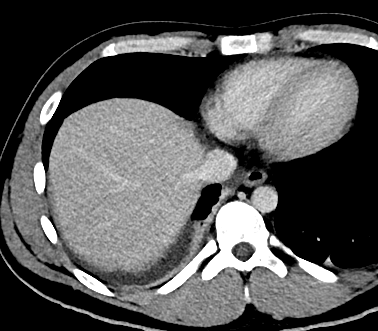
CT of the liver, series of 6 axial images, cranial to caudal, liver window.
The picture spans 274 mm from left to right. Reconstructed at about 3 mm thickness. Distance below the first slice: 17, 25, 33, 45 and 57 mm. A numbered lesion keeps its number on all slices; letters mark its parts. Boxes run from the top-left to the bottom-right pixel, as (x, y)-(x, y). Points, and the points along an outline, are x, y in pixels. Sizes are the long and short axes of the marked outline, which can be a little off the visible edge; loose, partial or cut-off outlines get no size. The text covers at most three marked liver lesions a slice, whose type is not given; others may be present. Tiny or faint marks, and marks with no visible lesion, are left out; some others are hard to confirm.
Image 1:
No marked lesion here. The liver measures about 85 HU.
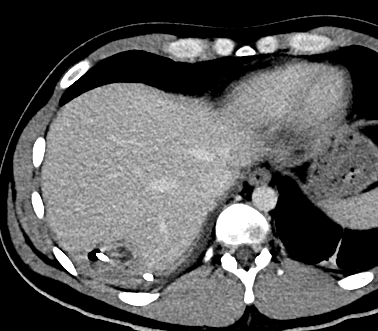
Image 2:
(1) A lobulated hypoattenuating mass is seen in the right liver lobe, posteriorly. It is hypoattenuating to the liver parenchyma by about 25 HU (50 versus 75 HU). Its attenuation is heterogeneous, from about 15 to 75 HU. Position: (124, 264).
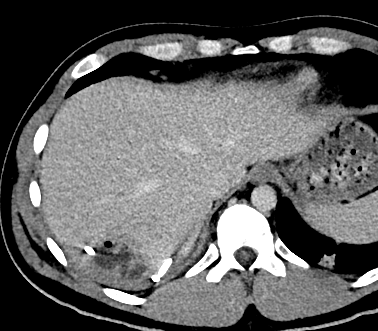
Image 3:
(1) A hypoattenuating lesion is seen in the right lobe, toward the back. It measures about 40 HU against about 80 HU in the liver around it. Its attenuation is heterogeneous, from about 15 to 70 HU. It lies at (122, 264).
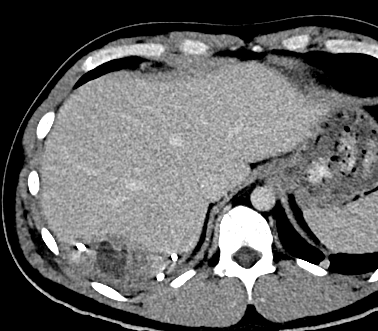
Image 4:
(1) There is an ovoid hypoattenuating mass in the right lobe, toward the back, measuring about 47 by 34 mm. It is hypoattenuating to the liver parenchyma by about 35 HU (45 versus 80 HU). It is heterogeneous, ranging from about 10 to 70 HU. Location on the image: (92, 233)-(149, 287).
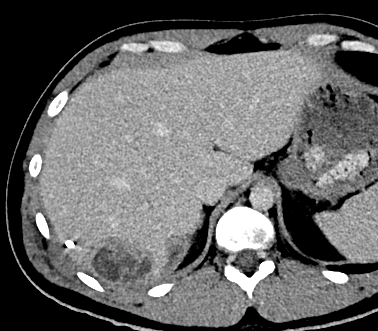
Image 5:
This slice shows two marked liver lesions. (1) Ovoid hypoattenuating lesion, 43 by 32 mm, in the right liver lobe, posteriorly, within (92, 238)-(151, 282). (2) 26 by 19 mm ovoid hypoattenuating lesion mostly in the right hepatic lobe, subcapsular, within (164, 235)-(192, 266). Lesion 1's attenuation is about 40 HU; the adjacent liver is about 75 HU.
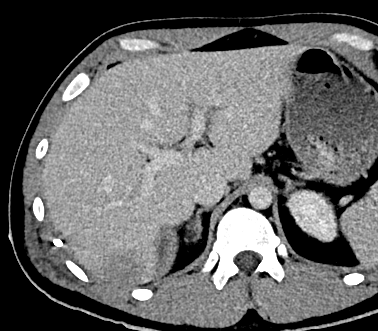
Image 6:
(2) Hypoattenuating mass in the right liver lobe, toward the back, abutting the liver capsule, about 30 by 18 mm. It is hypoattenuating to the liver parenchyma by about 30 HU (55 versus 85 HU). Its bounding box is (153, 228)-(176, 268).
IMPRESSION: These slices show two marked liver lesions in the right lobe.